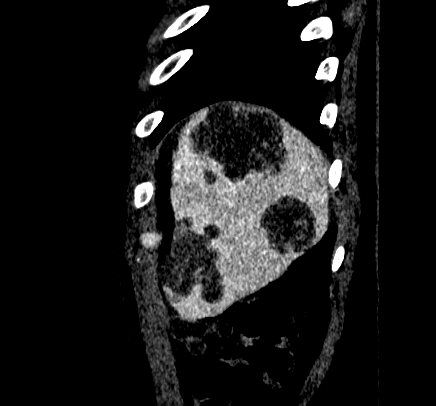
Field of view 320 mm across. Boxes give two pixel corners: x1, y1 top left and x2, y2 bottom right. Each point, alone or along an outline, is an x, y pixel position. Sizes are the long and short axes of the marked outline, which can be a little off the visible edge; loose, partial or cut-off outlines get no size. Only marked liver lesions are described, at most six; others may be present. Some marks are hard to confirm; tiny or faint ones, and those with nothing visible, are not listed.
Abdominal CT with intravenous contrast, portal venous phase, sagittal reconstruction, liver window.
FINDINGS: This plane shows three marked areas, which belong to two liver lesions. (1a) Hypoattenuating part, 72 by 60 mm, in the right lobe, within x1=190 y1=103 x2=284 y2=183. (1b) Lobulated hypoattenuating, poorly enhancing part, 66 by 46 mm overall, in the right hepatic lobe, within x1=159 y1=218 x2=222 y2=303. (2) Hypoattenuating lesion, 43 by 38 mm, in the right liver lobe, toward the back, within x1=262 y1=196 x2=315 y2=254. Part 1a is hypoattenuating to the liver parenchyma by about 80 HU (35 versus 115 HU). It enhances only in part.
Conclusion: Multiple liver lesions in the right lobe, up to 7.2 cm here. All are hypoattenuating to the liver.